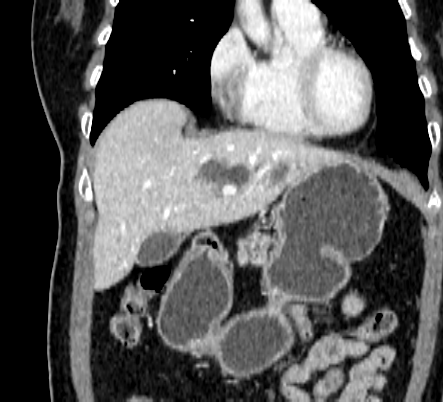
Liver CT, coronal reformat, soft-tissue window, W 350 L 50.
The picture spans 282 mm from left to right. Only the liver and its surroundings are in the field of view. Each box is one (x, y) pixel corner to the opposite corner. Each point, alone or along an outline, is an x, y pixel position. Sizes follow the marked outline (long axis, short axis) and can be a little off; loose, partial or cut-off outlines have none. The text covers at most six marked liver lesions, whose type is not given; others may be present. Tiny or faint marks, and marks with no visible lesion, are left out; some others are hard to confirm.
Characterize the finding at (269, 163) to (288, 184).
Oval hypoattenuating lesion in the left lobe, about 16 x 11 mm. It is hypoattenuating to the liver parenchyma by about 90 HU (45 versus 135 HU). It is well defined.
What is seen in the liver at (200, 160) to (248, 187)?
Hypoattenuating lesion mainly in the left lobe, about 32 x 17 mm overall. It is hypoattenuating to the liver parenchyma by about 115 HU (25 versus 140 HU). It may consist of adjoining lesions. Its margin is well defined.